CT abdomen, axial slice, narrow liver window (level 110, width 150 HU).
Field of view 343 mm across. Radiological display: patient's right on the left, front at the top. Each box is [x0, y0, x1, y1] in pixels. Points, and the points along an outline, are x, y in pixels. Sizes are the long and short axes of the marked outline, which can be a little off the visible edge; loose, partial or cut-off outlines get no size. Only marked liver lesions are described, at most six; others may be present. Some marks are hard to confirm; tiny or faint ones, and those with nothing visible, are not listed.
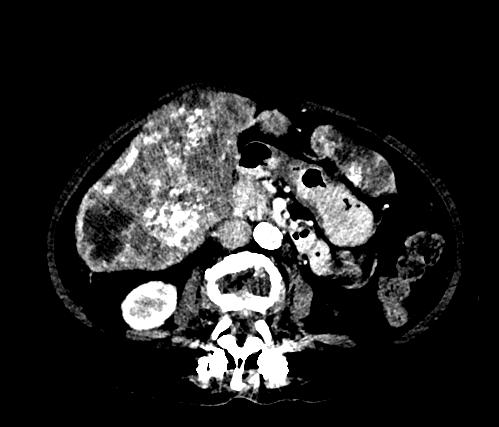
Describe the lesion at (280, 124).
Hypoattenuating lesion in the left lobe.
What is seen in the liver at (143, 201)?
Large heterogeneous mass in the liver, abutting the liver capsule.
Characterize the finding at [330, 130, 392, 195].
Hypoattenuating mass in the left liver lobe, about 55 x 28 mm. Its attenuation is about 85 HU; the adjacent liver is about 145 HU. Its attenuation is heterogeneous, from about 45 to 165 HU.